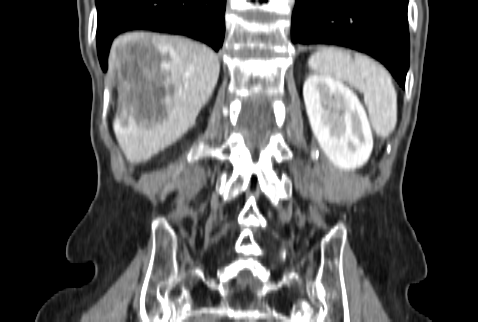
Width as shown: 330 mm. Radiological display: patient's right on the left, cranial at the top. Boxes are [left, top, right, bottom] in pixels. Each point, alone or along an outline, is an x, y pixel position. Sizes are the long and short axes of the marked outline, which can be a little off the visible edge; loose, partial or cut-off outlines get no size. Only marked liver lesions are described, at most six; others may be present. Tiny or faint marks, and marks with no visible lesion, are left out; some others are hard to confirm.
Abdominal CT, coronal reconstruction, abdominal window (level 50, width 400 HU).
On this image: This plane shows a hypoattenuating mass lesion in the right lobe, subcapsular, about 66 x 44 mm. Its attenuation is about 60 HU; the adjacent liver is about 145 HU. Its attenuation is heterogeneous, from about 30 to 120 HU. Its bounding box is [113, 38, 174, 127].
IMPRESSION: Hypoattenuating mass lesion in the right lobe, 6.6 cm on this plane.